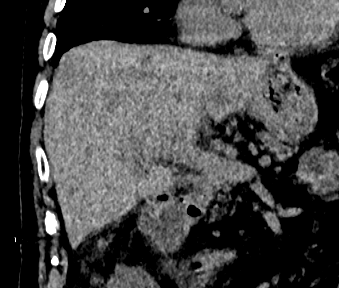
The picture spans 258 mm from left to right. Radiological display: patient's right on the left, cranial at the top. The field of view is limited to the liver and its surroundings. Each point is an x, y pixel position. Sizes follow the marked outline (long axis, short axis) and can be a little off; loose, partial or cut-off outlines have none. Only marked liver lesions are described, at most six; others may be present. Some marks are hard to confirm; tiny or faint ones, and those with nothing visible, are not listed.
CT abdomen, coronal reconstruction, narrow liver window (level 40, width 200 HU).
On this image: Rounded lesion in the left hepatic lobe, about 11 by 10 mm. It lies at (217, 98).
Impression: Rounded lesion, 1.1 cm, in the left hepatic lobe.